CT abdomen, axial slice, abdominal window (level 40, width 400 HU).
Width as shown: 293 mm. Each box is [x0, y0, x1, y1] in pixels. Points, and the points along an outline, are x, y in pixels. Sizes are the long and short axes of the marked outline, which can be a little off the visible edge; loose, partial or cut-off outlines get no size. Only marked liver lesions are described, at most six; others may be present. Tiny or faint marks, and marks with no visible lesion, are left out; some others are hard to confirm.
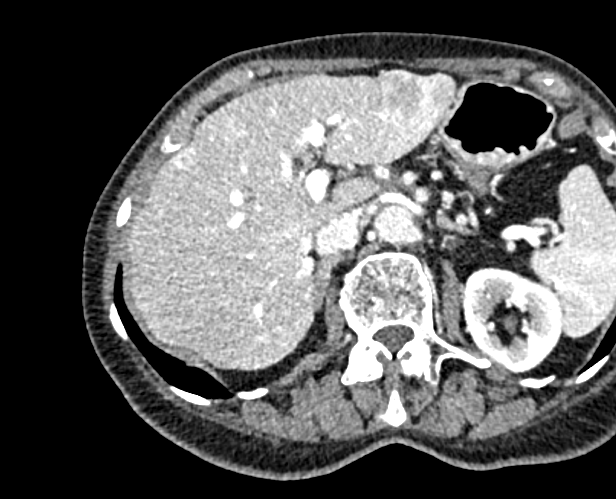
Description: There is a heterogeneous lesion in the left hepatic lobe. Its attenuation is heterogeneous, from about 110 to 225 HU. It lies at (407, 95).
IMPRESSION: Heterogeneous lesion in the left hepatic lobe on this slice.